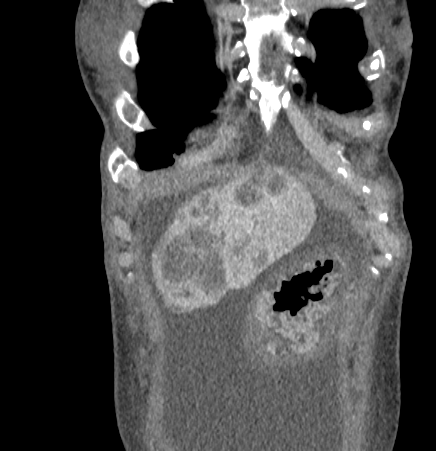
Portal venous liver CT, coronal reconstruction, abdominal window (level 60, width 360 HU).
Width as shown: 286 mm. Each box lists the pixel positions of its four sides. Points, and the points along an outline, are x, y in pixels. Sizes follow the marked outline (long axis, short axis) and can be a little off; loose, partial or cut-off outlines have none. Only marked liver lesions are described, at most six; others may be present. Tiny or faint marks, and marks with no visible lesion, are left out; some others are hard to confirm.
- Findings: This plane shows three marked areas, which belong to two liver lesions. (1a) Large hypoattenuating part in the liver, at (191, 256). (2) 37 x 19 mm hypoattenuating lesion in the left liver lobe, outline (269, 166) (275, 166) (284, 172) (285, 186) (282, 191) (280, 193) (271, 194) (263, 189) (261, 192) (261, 199) (254, 205) (245, 206) (238, 203) (235, 199) (236, 187) (242, 183) (246, 183) (252, 175) (260, 169) (268, 168). (1b) Hypoattenuating part, 25 x 12 mm overall, in the left liver lobe, outline (244, 239) (248, 239) (248, 250) (265, 251) (267, 256) (266, 263) (262, 266) (256, 266) (247, 253) (238, 255) (233, 252) (232, 248) (235, 245) (241, 244).
- Appearance: Part 1a's attenuation is about 65 HU; the adjacent liver is about 115 HU. It is partially enhancing, ranging from about 35 to 120 HU.
- Impression: Multiple liver lesions. All are hypoattenuating to the liver.